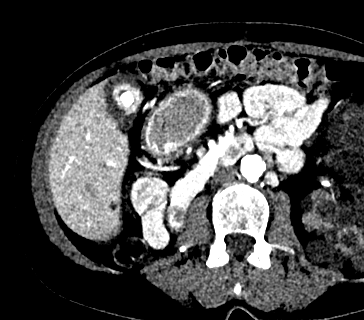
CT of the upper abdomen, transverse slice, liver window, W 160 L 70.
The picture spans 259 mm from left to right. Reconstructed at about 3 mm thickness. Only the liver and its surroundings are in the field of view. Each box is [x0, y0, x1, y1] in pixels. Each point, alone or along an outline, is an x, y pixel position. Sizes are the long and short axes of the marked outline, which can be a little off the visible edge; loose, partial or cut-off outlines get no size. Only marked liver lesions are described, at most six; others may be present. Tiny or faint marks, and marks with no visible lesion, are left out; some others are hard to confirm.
There is a hypoattenuating lesion in the right hepatic lobe, measuring about 0.6 cm. It is too small to characterize. Position: [110, 203, 117, 209].